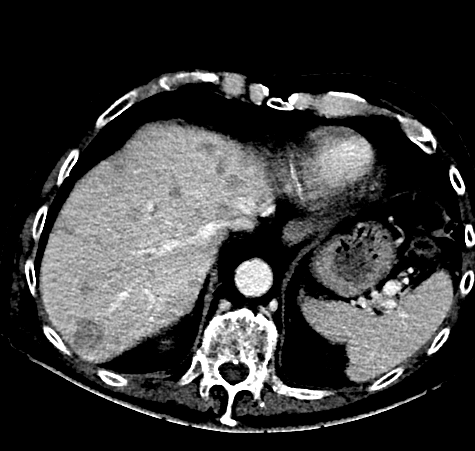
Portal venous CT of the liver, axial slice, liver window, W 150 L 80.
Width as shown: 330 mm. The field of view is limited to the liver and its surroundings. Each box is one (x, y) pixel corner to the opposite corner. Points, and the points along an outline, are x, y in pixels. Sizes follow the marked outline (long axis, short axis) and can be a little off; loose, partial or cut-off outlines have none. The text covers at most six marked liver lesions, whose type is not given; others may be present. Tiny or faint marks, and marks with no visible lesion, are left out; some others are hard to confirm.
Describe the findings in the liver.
There are at least four marked areas on this slice; they are parts of at least three liver lesions. (1) Round hypoattenuating focal lesion, 24 x 20 mm, in the right lobe, posteriorly, within (73, 318) to (103, 351). (2a) Mildly hypoattenuating part, in the left lobe, at (233, 182). (2b) Faintly hypoattenuating part in the left liver lobe, at (248, 157). (3) 9 mm hypoattenuating lesion in the liver, within (169, 186) to (181, 197).
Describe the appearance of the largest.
Lesion 1 is hypoattenuating to the liver parenchyma by about 25 HU (75 versus 100 HU).